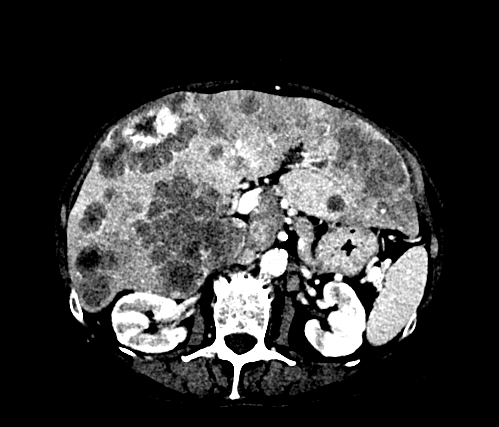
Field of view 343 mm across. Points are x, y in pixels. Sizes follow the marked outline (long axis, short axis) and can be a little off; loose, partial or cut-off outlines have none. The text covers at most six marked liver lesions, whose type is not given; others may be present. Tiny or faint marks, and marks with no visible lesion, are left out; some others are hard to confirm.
CT of the upper abdomen, transverse slice, liver window.
There are at least 11 marked areas on this slice; they are parts of at least five liver lesions. (1a) 84 by 77 mm hypoattenuating part in the liver, at (186, 228). (1b) 79 by 42 mm oval heterogeneous part in the liver, at (147, 141). (1c) 82 by 41 mm hypoattenuating part in the left liver lobe, at (373, 166). (2) 42 by 29 mm hypoattenuating mass in the right lobe, posteriorly, at (93, 264). (3) Hypoattenuating lesion, 23 by 15 mm, in the right hepatic lobe, at (94, 215). (1d) Rounded hypoattenuating part, 14 by 12 mm, in the left lobe, at (249, 105). Part 1a is hypoattenuating to the liver parenchyma by about 50 HU (85 versus 135 HU). Its attenuation is heterogeneous, from about 60 to 120 HU.